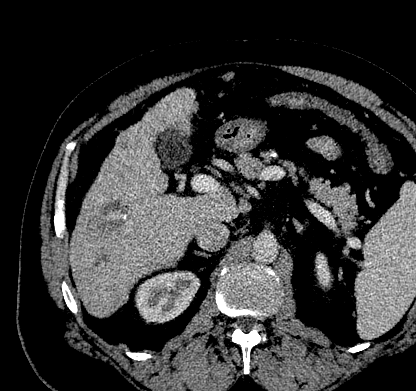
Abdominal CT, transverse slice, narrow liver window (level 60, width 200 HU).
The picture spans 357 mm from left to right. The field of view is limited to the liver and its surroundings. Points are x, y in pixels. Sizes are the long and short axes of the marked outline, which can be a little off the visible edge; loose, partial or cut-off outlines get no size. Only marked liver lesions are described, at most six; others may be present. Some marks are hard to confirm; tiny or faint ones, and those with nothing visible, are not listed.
Findings: This slice shows at least two marked liver lesions. (1) Slightly hypoattenuating mass, 3.1 x 2.4 cm, in the right lobe, at (110, 217). (2) 1.2 x 0.7 cm oval hypoattenuating lesion in the right hepatic lobe, toward the back, at (101, 258). Lesion 1 is hypoattenuating to the liver parenchyma by about 15 HU (55 versus 70 HU).
Conclusion: Multiple liver lesions in the right lobe, up to 3.1 cm here.